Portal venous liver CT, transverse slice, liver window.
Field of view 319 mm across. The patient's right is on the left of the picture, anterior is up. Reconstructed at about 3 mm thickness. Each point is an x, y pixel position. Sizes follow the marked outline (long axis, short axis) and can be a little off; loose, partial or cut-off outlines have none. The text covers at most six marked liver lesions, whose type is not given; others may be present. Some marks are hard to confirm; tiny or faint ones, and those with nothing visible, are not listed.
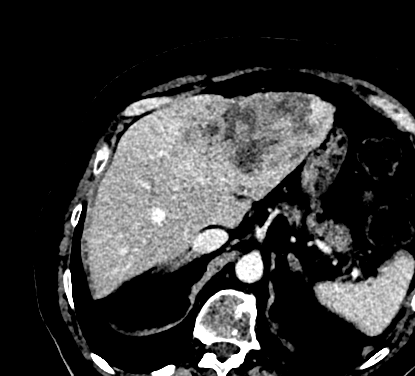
{"findings": "This slice shows a lobulated hypoattenuating mass lesion in the left hepatic lobe, about 108 by 57 mm overall.", "appearance": "It is hypoattenuating to the liver parenchyma by about 30 HU (70 versus 100 HU). It enhances only in part, measuring from about 35 to 95 HU. It could be a cluster of lesions or two adjacent lesions that have merged.", "impression": "Lobulated hypoattenuating mass lesion, 10.8 cm, in the left hepatic lobe."}